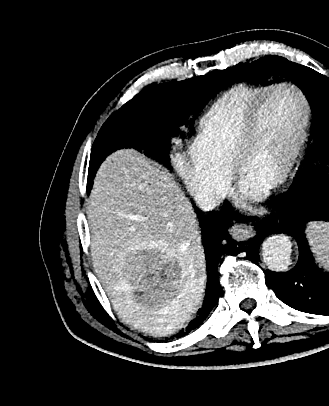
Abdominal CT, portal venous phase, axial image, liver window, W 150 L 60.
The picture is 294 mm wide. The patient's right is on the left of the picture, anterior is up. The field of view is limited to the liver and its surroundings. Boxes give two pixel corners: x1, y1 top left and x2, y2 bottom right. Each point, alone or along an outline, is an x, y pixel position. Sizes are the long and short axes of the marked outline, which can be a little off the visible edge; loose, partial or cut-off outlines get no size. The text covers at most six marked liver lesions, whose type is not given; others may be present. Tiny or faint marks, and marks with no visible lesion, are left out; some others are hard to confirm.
Findings: Rounded hypoattenuating lesion in the right lobe, posteriorly, about 57 x 52 mm. It is hypoattenuating to the liver parenchyma by about 25 HU (75 versus 100 HU). Its bounding box is x1=124 y1=249 x2=180 y2=308.
Impression: Rounded hypoattenuating lesion in the right lobe, 5.7 cm on this slice.